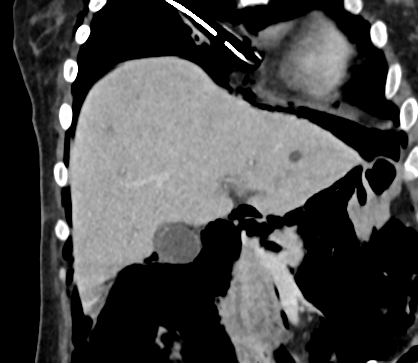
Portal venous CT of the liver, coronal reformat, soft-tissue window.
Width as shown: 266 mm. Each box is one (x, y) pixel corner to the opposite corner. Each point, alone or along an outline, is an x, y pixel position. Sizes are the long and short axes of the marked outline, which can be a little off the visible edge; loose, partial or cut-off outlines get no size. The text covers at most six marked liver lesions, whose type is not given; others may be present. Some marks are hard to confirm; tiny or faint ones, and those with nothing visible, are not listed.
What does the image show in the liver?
Hypoattenuating focal lesion in the liver, about 9 mm. At this size it is too small to characterize.
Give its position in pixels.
Its outline runs through 293,151 301,152 301,158 298,161 290,161 289,154.